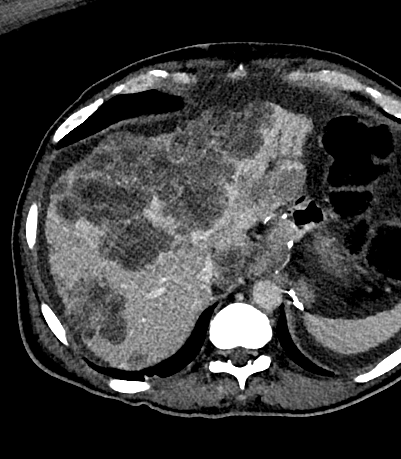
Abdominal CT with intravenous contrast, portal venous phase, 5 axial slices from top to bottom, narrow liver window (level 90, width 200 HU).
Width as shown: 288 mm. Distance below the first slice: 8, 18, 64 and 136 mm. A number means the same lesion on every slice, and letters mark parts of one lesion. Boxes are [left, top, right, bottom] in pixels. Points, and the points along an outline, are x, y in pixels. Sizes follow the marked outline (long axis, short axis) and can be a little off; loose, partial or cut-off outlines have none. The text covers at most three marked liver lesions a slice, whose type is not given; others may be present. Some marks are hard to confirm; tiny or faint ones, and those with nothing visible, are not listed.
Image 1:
There are four marked areas on this slice; they are parts of three liver lesions. (1a) Large hypoattenuating part, in the liver, at (193, 181). (2) Hypoattenuating, poorly enhancing mass, 5.4 x 4.4 cm, in the right hepatic lobe, toward the back, within [66, 279, 126, 343]. (1b) 2.9 x 2.1 cm ovoid poorly enhancing, hypoattenuating part in the liver, within [214, 248, 242, 285]. Part 1a measures about 55 HU against about 105 HU in the liver around it. It enhances only in part, measuring from about 30 to 90 HU.
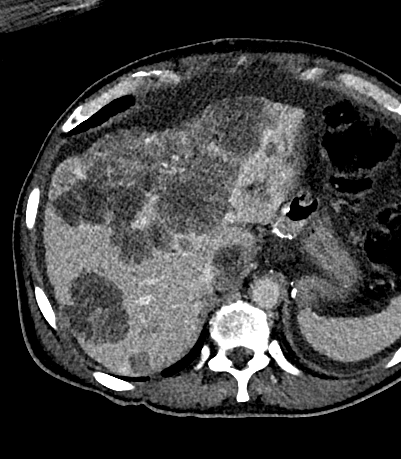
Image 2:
This slice shows at least eight marked areas, which belong to at least four liver lesions. (1a) Large hypoattenuating part in the liver, at (110, 191). (2) Rounded hypoattenuating, poorly enhancing lesion, 5.6 x 4.7 cm, in the right hepatic lobe, posteriorly, within [61, 273, 128, 344]. (1b) 4.7 x 4.3 cm hypoattenuating, poorly enhancing part in the left lobe, within [211, 98, 275, 158]. Part 1a is hypoattenuating to the liver parenchyma by about 45 HU (55 versus 100 HU). It is partially enhancing, ranging from about 30 to 90 HU.
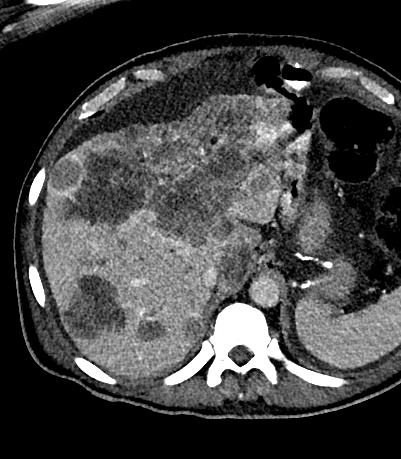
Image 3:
This slice shows six marked areas, which belong to four liver lesions. (1a) Large hypoattenuating part in the liver, at (109, 186). (2) Round poorly enhancing, hypoattenuating mass lesion, 4.8 x 4.5 cm, in the right lobe, toward the back, within [63, 275, 126, 339]. (1b) Poorly enhancing, hypoattenuating part, 3.1 x 2.4 cm, in the liver, within [217, 246, 252, 284]. Part 1a is hypoattenuating to the liver parenchyma by about 40 HU (60 versus 100 HU). It enhances only in part, measuring from about 30 to 90 HU.
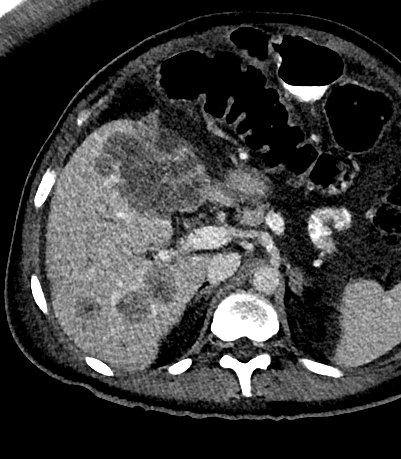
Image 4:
At least three marked liver lesions are seen on this slice. (1) Large poorly enhancing, hypoattenuating mass lesion in the liver, at (158, 177). This slice passes near its lower end. (3) Lobulated hypoattenuating lesion in the right lobe, toward the back, 4.6 x 2.6 cm overall, outline 155,268 163,270 172,279 176,290 173,299 166,303 153,302 150,305 149,314 145,319 141,321 130,322 125,320 116,307 117,303 121,298 131,292 144,291 146,289 146,275. (4) 1.8 x 1.7 cm hypoattenuating lesion in the right hepatic lobe, toward the back, within [76, 298, 100, 321]. Lesion 1's attenuation is about 60 HU; the adjacent liver is about 105 HU.
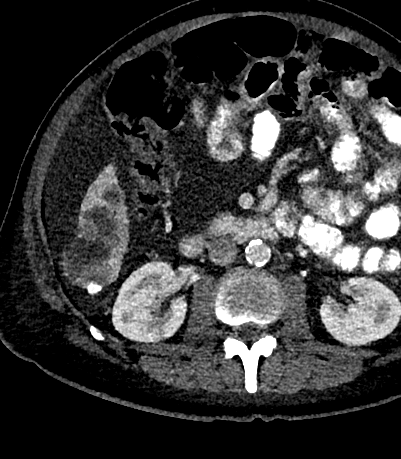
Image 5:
One marked liver lesion appears as two separate parts on this slice. (5a) Large part in the right liver lobe, at (85, 257). (5b) Round hypoattenuating, poorly enhancing part, 1.3 x 1.2 cm, in the right lobe, within [103, 189, 120, 205]. Part 5a enhances only in part, measuring from about 15 to 85 HU.
Summary: More than 15 liver lesions are marked in the scan in both lobes.